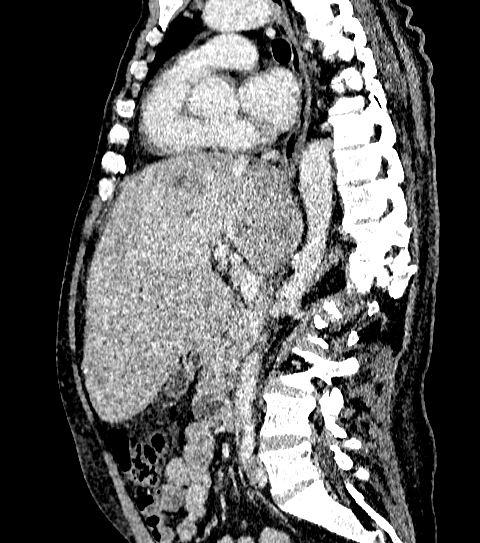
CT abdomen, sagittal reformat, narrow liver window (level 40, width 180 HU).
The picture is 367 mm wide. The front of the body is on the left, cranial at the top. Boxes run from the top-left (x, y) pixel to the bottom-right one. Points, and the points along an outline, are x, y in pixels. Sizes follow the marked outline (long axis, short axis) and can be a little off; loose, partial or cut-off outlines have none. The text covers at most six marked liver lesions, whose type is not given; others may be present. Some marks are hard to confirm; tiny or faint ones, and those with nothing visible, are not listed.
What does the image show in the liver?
This plane shows at least two marked liver lesions. (1) Mildly hypoattenuating lesion in the left hepatic lobe, at (192, 188). (2) Slightly hypoattenuating lesion, in the left lobe, at (190, 278).
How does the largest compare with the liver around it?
Lesion 1 is hypoattenuating to the liver parenchyma by about 10 HU (65 versus 75 HU).